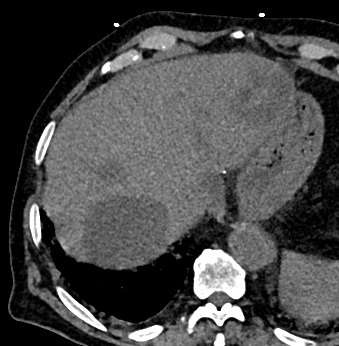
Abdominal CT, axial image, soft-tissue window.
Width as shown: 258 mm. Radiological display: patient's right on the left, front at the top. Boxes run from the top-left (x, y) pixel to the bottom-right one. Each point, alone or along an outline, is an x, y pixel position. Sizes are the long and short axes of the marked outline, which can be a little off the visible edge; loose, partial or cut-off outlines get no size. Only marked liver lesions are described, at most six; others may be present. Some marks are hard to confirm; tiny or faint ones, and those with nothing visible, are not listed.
On this image: Four focal liver lesions are marked on this slice. (1) Lesion, 70 x 56 mm, in the right hepatic lobe, subcapsular, within (82, 196) to (166, 267). (2) Lesion, in the left hepatic lobe, at (272, 91). (3) 20 x 16 mm lesion in the right lobe, within (97, 160) to (122, 180). (4) Focal lesion, 20 x 15 mm, in the liver, abutting the liver capsule, within (201, 171) to (222, 194).
Summary: Four liver lesions in both lobes on this slice.